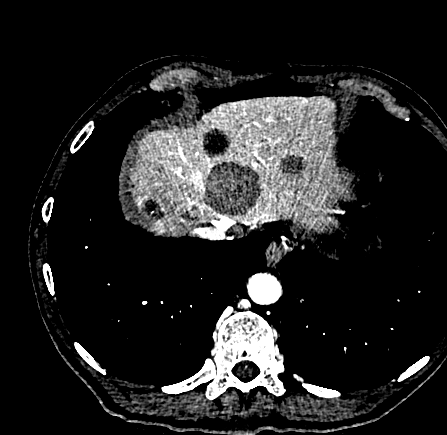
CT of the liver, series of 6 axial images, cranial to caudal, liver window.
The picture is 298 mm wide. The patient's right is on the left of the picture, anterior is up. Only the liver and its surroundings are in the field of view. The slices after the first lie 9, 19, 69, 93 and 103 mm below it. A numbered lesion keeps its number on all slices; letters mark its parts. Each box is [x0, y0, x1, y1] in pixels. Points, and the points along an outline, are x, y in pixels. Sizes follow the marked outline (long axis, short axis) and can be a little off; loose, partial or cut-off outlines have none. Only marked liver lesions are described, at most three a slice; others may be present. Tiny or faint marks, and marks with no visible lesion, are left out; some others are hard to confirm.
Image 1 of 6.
Four focal liver lesions are marked on this slice. (1) Hypoattenuating mass lesion, 3.9 x 3.8 cm, mostly in the left hepatic lobe, within [205, 162, 259, 215]. (2) Hypoattenuating lesion in the liver, subcapsular, at (149, 213). (3) 1.8 x 1.7 cm rounded hypoattenuating lesion in the left liver lobe, within [204, 130, 228, 155]. Lesion 1 measures about 85 HU against about 145 HU in the liver around it. It is well circumscribed.
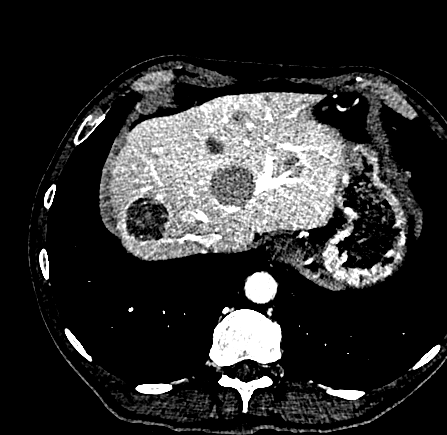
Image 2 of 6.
Five marked liver lesions are seen on this slice. (1) Round hypoattenuating lesion, 3.0 x 2.7 cm, in the left hepatic lobe, within [210, 166, 254, 205]. (2) 3.0 x 2.9 cm hypoattenuating lesion mainly in the right lobe, within [126, 198, 166, 239]. (4) 1.4 x 1.1 cm hypoattenuating lesion in the left liver lobe, within [283, 156, 301, 175]. Lesion 1 is hypoattenuating to the liver parenchyma by about 55 HU (100 versus 155 HU). Its margin is well defined.
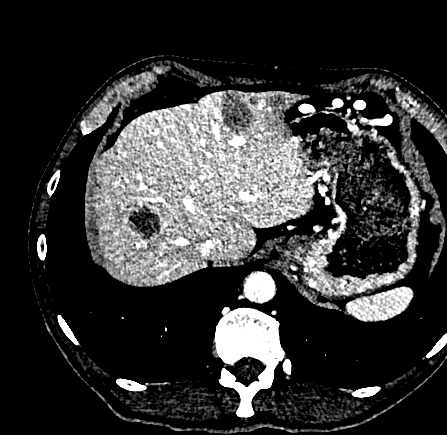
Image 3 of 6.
This slice shows three marked liver lesions. (5) Oval hypoattenuating focal lesion, 2.8 x 2.0 cm, in the left lobe, within [222, 93, 251, 132]. (2) Hypoattenuating lesion, 2.2 x 1.7 cm, mostly in the right hepatic lobe, within [129, 207, 159, 236]. (6) Hypoattenuating lesion in the left lobe, at (276, 101). Lesion 5 measures about 85 HU against about 145 HU in the liver around it.
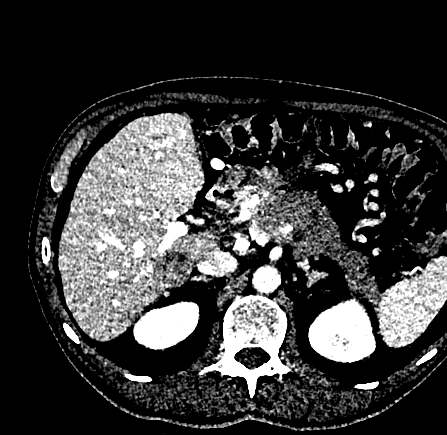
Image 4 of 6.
Two marked liver lesions are seen on this slice. (7) 2.5 x 2.4 cm rounded hypoattenuating focal lesion in the right lobe, subcapsular, within [155, 248, 190, 284]. (8) Hypoattenuating focal lesion, in the liver, at (159, 138). Lesion 7 measures about 90 HU against about 135 HU in the liver around it. Its attenuation is heterogeneous, from about 40 to 135 HU.
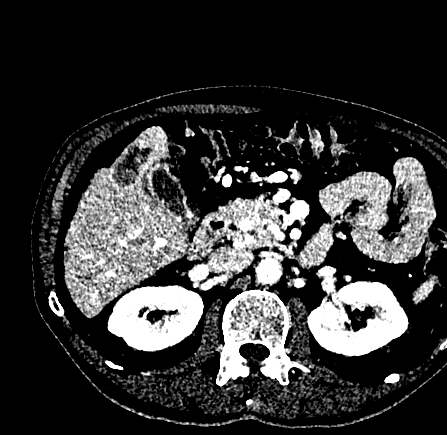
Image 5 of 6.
(9) This slice shows a hypoattenuating mass lesion mainly in the right lobe, subcapsular, about 3.1 x 1.8 cm. It measures about 65 HU against about 140 HU in the liver around it. It is heterogeneous. Position: [114, 146, 148, 184].
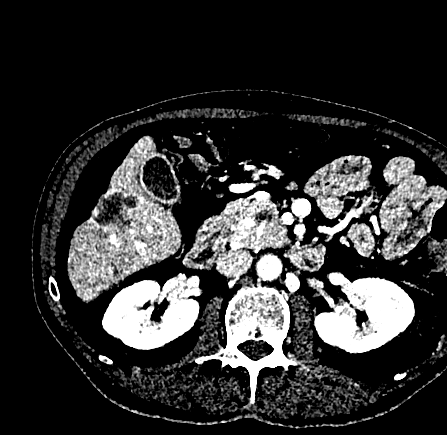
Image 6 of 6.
(10) There is an ovoid hypoattenuating lesion in the right hepatic lobe, measuring about 3.0 x 1.9 cm. It measures about 50 HU against about 135 HU in the liver around it. It is heterogeneous. Its bounding box is [97, 195, 136, 224].
Impression: More than 15 liver lesions are marked in the scan in both lobes. The largest is 3.7 x 3.6 x 2.9 cm in extent (transverse x anteroposterior x craniocaudal), about 20 mL.